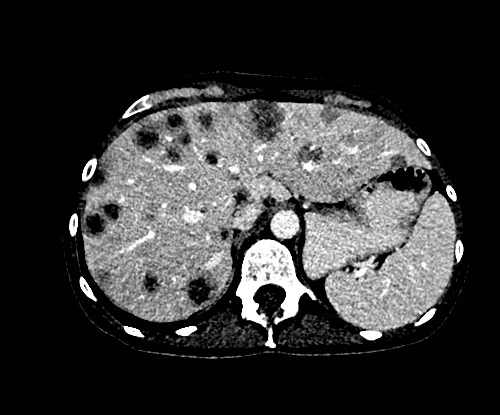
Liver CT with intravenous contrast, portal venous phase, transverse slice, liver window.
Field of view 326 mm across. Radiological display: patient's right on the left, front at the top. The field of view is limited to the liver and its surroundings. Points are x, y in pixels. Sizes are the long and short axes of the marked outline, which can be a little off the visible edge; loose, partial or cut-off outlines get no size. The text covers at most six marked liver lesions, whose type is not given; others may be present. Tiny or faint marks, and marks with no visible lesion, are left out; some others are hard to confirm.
On this image: More than 12 liver lesions are marked on this slice. (1) Hypoattenuating lesion, in the liver, at (149, 137). (2a) Rounded hypoattenuating part in the left liver lobe, abutting the liver capsule, at (264, 119). It is larger on the slices below. (3) 2.0 x 1.9 cm round hypoattenuating, poorly enhancing focal lesion mainly in the right lobe, at (202, 290). (4) 2.8 x 1.4 cm poorly enhancing, hypoattenuating focal lesion in the right hepatic lobe, at (95, 224). (5) 1.4 x 0.9 cm ovoid hypoattenuating focal lesion in the left lobe, at (307, 153). (2b) Round hypoattenuating part, in the liver, at (205, 119). This slice passes near its upper end. Lesion 1 is hypoattenuating to the liver parenchyma by about 65 HU (75 versus 140 HU). It enhances only in part. It may consist of adjoining lesions.
Conclusion: Multiple liver lesions in both lobes. All are hypoattenuating to the liver.